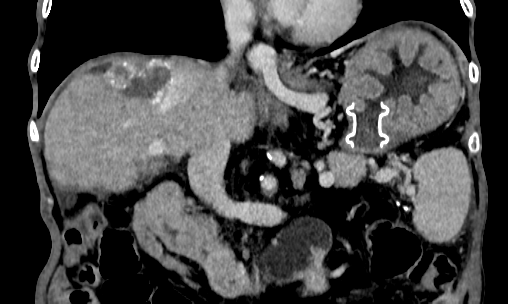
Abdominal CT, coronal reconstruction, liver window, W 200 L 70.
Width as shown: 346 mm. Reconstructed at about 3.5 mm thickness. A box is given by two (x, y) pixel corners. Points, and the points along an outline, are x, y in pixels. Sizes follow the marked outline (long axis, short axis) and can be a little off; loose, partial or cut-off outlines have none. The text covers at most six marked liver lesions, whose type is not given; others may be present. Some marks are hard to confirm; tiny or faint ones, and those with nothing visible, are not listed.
There is a lobulated hypoattenuating mass lesion in the right liver lobe. It measures about 50 HU against about 80 HU in the liver around it. It is heterogeneous, ranging from about 30 to 90 HU. Its outline is notched, as when neighboring lesions touch. It lies at (143, 80).